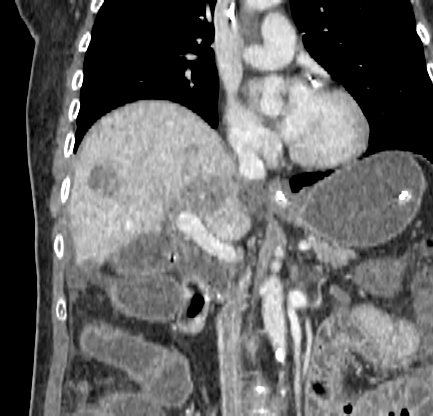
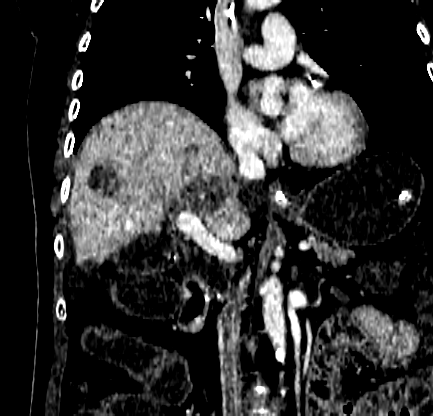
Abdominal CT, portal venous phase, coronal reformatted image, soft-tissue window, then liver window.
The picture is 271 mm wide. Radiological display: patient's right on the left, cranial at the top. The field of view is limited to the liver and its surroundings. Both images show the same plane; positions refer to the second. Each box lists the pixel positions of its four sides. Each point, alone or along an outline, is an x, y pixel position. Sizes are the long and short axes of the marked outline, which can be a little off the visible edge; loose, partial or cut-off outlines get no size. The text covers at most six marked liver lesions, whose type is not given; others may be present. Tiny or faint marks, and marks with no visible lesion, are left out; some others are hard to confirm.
FINDINGS: This plane shows two marked liver lesions. (1) Hypoattenuating lesion in the liver, at (205, 194). (2) 2.3 x 2.0 cm rounded hypoattenuating focal lesion in the right liver lobe, within left=88, top=163, right=120, bottom=197. Lesion 1 is hypoattenuating to the liver parenchyma by about 55 HU (70 versus 125 HU). It enhances unevenly, from about 40 to 125 HU. It could be a cluster of lesions or two adjacent lesions that have merged.
Impression: Multiple liver lesions.